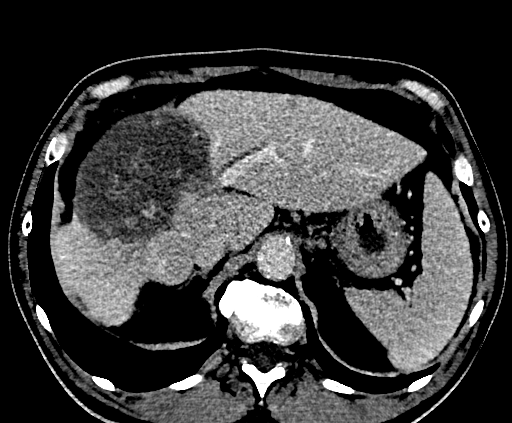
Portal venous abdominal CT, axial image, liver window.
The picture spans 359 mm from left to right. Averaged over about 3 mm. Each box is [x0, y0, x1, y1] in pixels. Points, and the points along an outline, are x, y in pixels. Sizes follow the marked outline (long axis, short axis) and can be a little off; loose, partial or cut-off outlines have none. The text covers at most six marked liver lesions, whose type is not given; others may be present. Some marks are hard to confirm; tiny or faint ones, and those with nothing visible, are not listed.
{"findings": "This slice shows a hypoattenuating, poorly enhancing mass lesion mainly in the right lobe, subcapsular, about 107 by 79 mm.", "appearance": "It is hypoattenuating to the liver parenchyma by about 50 HU (40 versus 90 HU).", "position": "It lies within [75, 111, 210, 244].", "impression": "Hypoattenuating, poorly enhancing mass lesion mainly in the right lobe, 10.7 cm on this slice."}